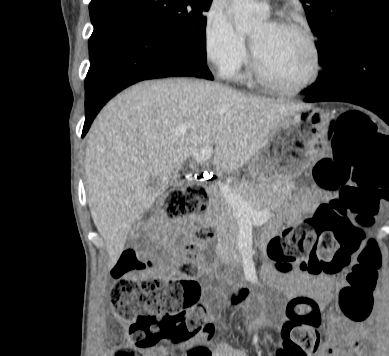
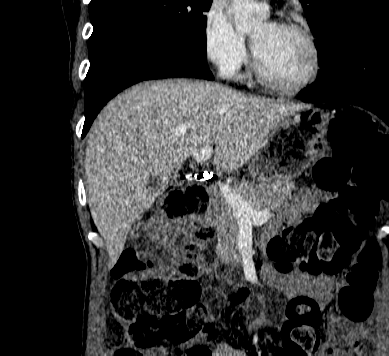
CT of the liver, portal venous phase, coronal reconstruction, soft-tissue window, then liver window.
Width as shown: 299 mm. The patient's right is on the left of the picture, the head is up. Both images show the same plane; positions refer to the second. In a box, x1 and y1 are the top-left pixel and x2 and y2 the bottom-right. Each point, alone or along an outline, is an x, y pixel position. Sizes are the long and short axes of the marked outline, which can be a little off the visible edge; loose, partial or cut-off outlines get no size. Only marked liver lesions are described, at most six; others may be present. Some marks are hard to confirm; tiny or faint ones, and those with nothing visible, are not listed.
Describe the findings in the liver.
Round poorly enhancing, hypoattenuating lesion in the right liver lobe, about 13 x 12 mm.
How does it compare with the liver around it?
Its attenuation is about 55 HU; the adjacent liver is about 105 HU.
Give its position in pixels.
Its outline runs through 153,176 158,176 161,180 160,188 157,191 152,191 146,185 148,178.